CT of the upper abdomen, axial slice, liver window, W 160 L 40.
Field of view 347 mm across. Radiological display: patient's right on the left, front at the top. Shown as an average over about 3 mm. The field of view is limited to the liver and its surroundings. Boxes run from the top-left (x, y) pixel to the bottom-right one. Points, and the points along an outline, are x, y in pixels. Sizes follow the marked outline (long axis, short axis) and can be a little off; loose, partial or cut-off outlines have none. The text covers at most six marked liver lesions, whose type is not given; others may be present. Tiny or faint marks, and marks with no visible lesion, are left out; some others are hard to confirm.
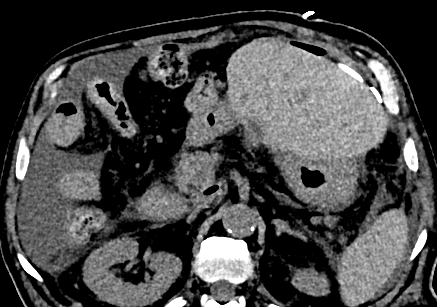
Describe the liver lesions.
Focal lesion in the left hepatic lobe.
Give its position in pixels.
It lies at (253, 129).